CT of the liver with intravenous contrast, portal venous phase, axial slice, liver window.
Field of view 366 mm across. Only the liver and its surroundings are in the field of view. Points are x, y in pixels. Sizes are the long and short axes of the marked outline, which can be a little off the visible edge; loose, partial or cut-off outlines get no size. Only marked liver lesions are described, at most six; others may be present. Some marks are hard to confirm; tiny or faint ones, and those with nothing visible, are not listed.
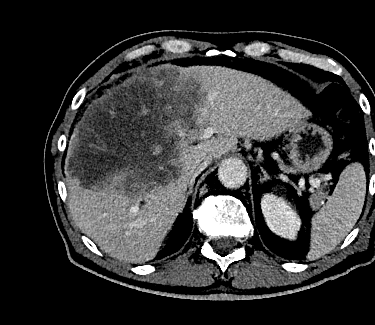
On this image: There is a poorly enhancing, hypoattenuating mass lesion mostly in the right hepatic lobe, measuring about 156 by 107 mm. It measures about 40 HU against about 90 HU in the liver around it.
IMPRESSION: Poorly enhancing, hypoattenuating mass lesion, 15.6 cm, mostly in the right hepatic lobe.